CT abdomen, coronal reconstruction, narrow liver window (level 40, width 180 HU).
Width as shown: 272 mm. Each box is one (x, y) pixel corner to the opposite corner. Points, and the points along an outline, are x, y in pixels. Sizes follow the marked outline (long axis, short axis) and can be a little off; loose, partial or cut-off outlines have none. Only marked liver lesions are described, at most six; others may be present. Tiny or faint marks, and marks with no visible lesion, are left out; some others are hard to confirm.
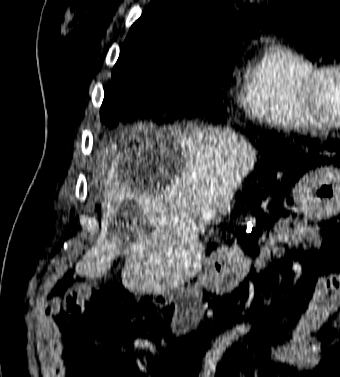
Description: One marked liver lesion appears as two separate parts on this plane. (1a) 6.2 x 5.4 cm hypoattenuating part in the liver, within (116, 127) to (185, 196). (1b) Hypoattenuating part, 4.0 x 3.6 cm, in the right hepatic lobe, within (106, 200) to (153, 246). Part 1a is hypoattenuating to the liver parenchyma by about 50 HU (15 versus 65 HU).